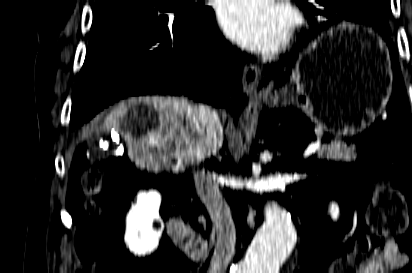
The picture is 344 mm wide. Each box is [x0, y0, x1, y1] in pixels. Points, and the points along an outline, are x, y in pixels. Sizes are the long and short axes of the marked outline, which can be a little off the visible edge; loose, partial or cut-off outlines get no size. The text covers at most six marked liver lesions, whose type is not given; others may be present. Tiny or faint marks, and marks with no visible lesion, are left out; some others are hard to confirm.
CT of the upper abdomen, coronal reconstruction, liver window.
Rounded hypoattenuating lesion in the liver, about 3.6 x 3.1 cm. It is hypoattenuating to the liver parenchyma by about 70 HU (55 versus 125 HU). Position: [119, 102, 159, 137].